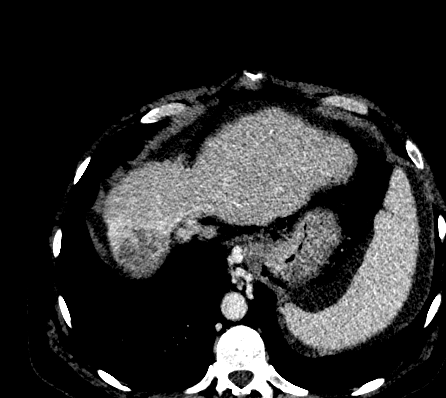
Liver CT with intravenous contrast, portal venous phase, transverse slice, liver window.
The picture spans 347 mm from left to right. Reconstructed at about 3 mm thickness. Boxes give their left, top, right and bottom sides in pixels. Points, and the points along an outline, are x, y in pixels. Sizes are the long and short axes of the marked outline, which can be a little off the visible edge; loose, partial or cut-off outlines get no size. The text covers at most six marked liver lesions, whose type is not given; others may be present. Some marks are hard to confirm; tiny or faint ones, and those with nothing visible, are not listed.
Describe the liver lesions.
There is a rounded hypoattenuating mass lesion mainly in the right lobe, measuring about 3.7 x 3.6 cm.
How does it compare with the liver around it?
It measures about 80 HU against about 115 HU in the liver around it.
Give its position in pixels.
Position: left=118, top=230, right=162, bottom=274.